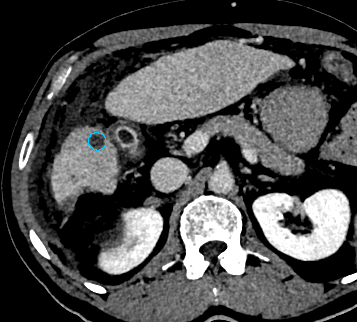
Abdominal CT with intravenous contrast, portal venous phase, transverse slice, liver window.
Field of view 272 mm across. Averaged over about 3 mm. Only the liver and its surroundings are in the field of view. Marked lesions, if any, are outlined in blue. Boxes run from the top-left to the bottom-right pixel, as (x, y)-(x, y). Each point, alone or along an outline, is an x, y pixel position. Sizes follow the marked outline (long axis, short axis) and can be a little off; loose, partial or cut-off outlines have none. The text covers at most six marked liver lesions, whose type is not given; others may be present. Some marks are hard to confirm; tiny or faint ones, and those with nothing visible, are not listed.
A rounded hypoattenuating lesion is seen in the right hepatic lobe; it measures about 1.3 x 1.2 cm on this slice. It measures about 35 HU against about 100 HU in the liver around it. It is well defined.